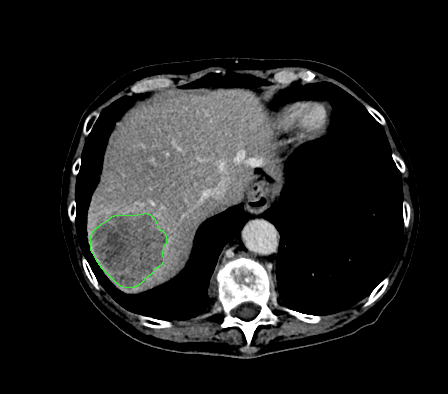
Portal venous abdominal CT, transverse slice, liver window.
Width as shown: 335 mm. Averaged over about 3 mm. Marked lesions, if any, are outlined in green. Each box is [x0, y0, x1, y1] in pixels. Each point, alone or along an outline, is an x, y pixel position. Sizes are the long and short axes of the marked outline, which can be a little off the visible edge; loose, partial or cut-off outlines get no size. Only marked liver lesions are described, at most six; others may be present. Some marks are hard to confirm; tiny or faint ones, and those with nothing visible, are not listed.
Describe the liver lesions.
There is a hypoattenuating mass lesion in the right hepatic lobe, subcapsular, measuring about 57 x 56 mm.
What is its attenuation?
It measures about 65 HU against about 90 HU in the liver around it.